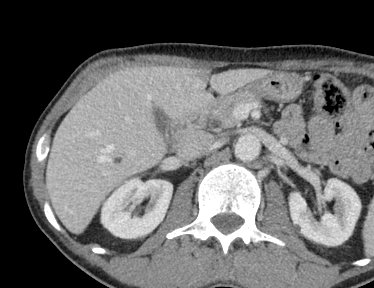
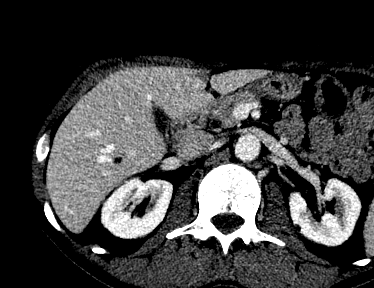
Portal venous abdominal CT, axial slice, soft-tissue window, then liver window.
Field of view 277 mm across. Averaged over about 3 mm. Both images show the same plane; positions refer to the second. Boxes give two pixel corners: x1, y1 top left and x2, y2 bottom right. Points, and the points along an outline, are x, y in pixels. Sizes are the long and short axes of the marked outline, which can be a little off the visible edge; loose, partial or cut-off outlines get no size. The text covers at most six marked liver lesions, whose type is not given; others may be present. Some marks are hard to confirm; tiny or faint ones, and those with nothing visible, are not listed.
FINDINGS: Two focal liver lesions are marked on this slice. (1) Hypoattenuating focal lesion, in the left hepatic lobe, at (203, 73). (2) 0.7 cm hypoattenuating lesion in the right lobe, within x1=113 y1=156 x2=121 y2=163. Lesion 2 is too small to characterize.
Conclusion: Multiple liver lesions in both lobes.